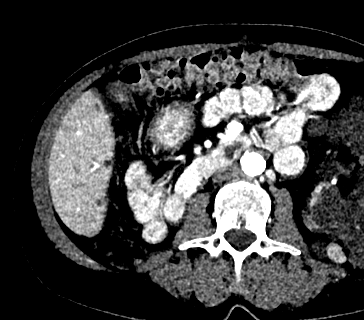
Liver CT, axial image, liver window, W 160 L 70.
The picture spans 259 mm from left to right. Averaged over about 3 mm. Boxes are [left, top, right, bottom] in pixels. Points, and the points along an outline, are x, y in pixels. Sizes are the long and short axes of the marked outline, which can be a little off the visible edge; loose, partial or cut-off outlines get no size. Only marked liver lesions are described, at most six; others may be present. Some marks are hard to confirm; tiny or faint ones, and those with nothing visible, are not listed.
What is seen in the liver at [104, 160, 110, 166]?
Hypoattenuating lesion in the right liver lobe, about 5 mm. It is too small to characterize.
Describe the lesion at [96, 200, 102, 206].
Hypoattenuating lesion in the right liver lobe, about 5 mm. It is too small to characterize.